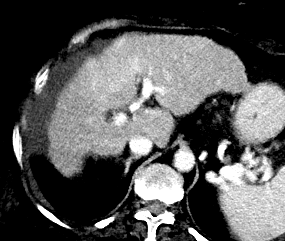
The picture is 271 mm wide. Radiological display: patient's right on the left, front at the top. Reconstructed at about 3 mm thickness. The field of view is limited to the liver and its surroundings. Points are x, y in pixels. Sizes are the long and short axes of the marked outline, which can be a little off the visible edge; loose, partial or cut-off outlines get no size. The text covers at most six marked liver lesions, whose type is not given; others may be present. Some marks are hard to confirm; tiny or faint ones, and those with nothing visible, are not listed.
CT of the liver, portal venous phase, axial slice, narrow liver window (level 50, width 200 HU).
Findings: Slightly hyperattenuating mass in the liver. Its attenuation is about 100 HU; the adjacent liver is about 85 HU. Position: (107, 79).
Impression: Slightly hyperattenuating mass in the liver on this slice.